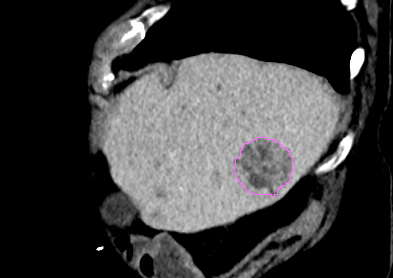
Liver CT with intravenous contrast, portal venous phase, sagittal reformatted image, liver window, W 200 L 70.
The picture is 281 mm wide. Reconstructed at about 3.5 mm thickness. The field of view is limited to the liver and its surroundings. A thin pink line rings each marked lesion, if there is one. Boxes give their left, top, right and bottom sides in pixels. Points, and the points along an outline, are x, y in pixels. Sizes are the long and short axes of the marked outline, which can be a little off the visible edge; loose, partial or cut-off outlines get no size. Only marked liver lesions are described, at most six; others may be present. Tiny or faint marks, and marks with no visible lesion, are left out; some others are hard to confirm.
Round hypoattenuating mass in the right lobe, about 4.2 x 4.1 cm. Its attenuation is about 65 HU; the adjacent liver is about 105 HU. It is partially enhancing, ranging from about 35 to 90 HU.